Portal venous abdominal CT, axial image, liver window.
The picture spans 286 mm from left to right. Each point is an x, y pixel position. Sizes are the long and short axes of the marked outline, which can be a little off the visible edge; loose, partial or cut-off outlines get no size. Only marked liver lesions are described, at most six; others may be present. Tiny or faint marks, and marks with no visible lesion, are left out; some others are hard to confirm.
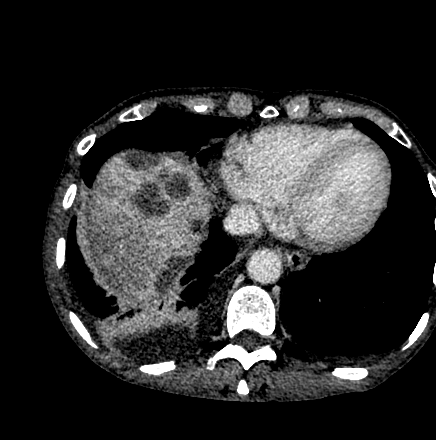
This slice shows three marked areas, which belong to two liver lesions. (1a) Lobulated hypoattenuating part in the liver, at (161, 185). It is larger on the slices below. (1b) Lobulated hypoattenuating, poorly enhancing part in the right liver lobe, at (173, 265). This slice passes near its upper end. (2) 11 x 10 mm hypoattenuating, poorly enhancing focal lesion in the liver, subcapsular, at (198, 226). Part 1a measures about 60 HU against about 110 HU in the liver around it. It enhances only in part, measuring from about 35 to 110 HU. It could be a cluster of lesions or two adjacent lesions that have merged.